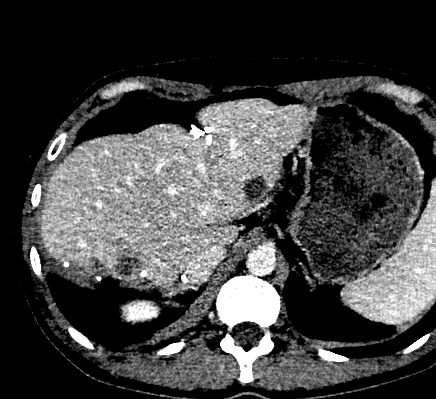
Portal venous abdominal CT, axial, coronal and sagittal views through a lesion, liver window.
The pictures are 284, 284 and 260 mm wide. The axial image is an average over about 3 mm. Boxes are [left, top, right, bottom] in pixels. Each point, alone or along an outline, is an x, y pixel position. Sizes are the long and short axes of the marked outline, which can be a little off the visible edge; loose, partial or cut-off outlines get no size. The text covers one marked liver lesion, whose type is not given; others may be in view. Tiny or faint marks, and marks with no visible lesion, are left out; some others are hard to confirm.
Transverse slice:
Rounded hypoattenuating lesion in the liver, about 17 x 15 mm. It is hypoattenuating to the liver parenchyma by about 70 HU (40 versus 110 HU). It is well circumscribed. It lies within [244, 177, 266, 201].
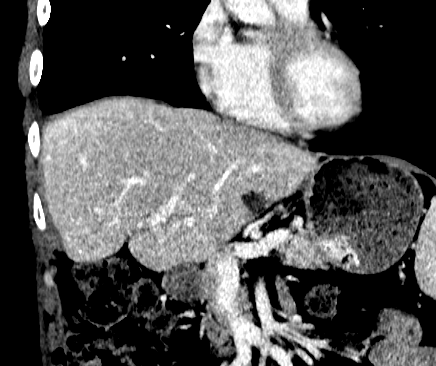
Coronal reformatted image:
17 x 15 mm. Position: [243, 192, 266, 214].
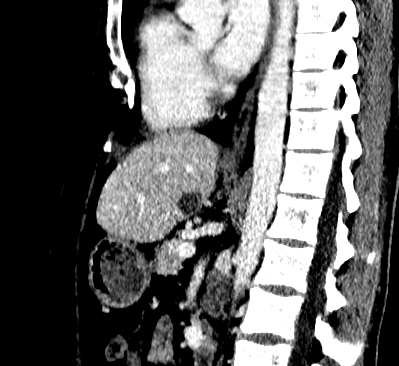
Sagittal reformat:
17 x 15 mm. It lies within [177, 192, 201, 214].
Summary: The lesion spans 16 mm transverse, 16 mm anteroposterior and 16 mm craniocaudal, volume about 1.9 mL.